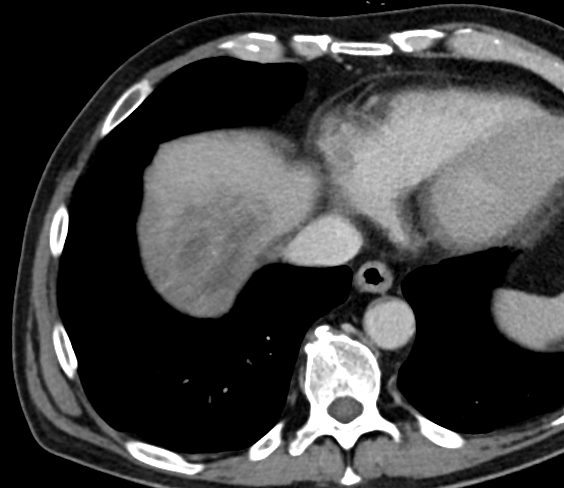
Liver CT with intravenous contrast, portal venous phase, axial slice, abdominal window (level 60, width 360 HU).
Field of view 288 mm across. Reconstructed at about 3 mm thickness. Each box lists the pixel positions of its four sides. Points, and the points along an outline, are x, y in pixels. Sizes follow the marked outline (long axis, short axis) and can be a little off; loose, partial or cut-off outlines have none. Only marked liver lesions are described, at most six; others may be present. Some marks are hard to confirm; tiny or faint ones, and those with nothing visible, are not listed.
On this image: An oval hypoattenuating mass lesion is seen mostly in the right hepatic lobe, subcapsular; it measures about 68 x 48 mm on this slice. It measures about 50 HU against about 95 HU in the liver around it. It is partially enhancing, ranging from about 25 to 75 HU. Outline: (221, 189) (247, 193) (259, 198) (265, 204) (268, 215) (269, 240) (265, 248) (255, 256) (253, 268) (235, 292) (229, 305) (225, 309) (214, 313) (200, 312) (182, 305) (166, 291) (166, 284) (159, 280) (158, 270) (154, 262) (181, 207) (186, 202).
IMPRESSION: Oval hypoattenuating mass lesion mostly in the right hepatic lobe, 6.8 cm on this slice.